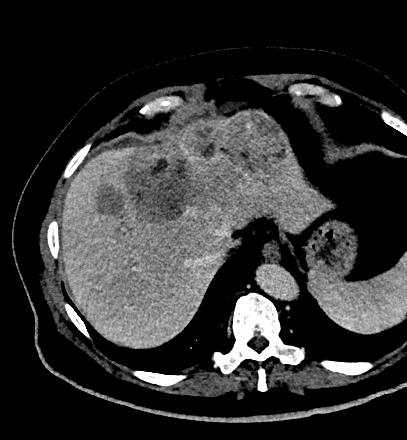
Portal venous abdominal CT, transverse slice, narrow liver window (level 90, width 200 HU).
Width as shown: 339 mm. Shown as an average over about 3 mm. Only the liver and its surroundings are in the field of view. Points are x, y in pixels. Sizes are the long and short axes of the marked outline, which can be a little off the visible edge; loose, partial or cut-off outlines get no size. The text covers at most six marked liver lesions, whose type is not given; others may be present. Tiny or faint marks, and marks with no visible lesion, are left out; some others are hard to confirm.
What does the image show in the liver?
This slice shows a hypoattenuating lesion in the liver, about 168 x 69 mm overall.
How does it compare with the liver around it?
Its attenuation is about 75 HU; the adjacent liver is about 95 HU. It enhances unevenly, from about 40 to 100 HU. Its outline is notched, as when neighboring lesions touch.